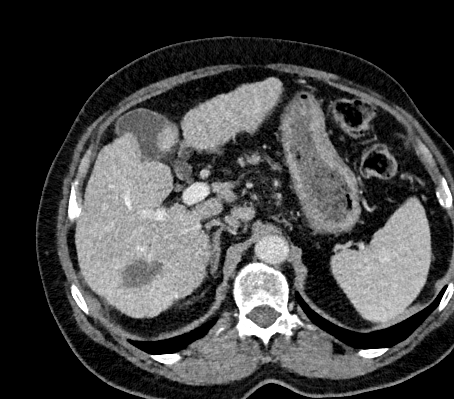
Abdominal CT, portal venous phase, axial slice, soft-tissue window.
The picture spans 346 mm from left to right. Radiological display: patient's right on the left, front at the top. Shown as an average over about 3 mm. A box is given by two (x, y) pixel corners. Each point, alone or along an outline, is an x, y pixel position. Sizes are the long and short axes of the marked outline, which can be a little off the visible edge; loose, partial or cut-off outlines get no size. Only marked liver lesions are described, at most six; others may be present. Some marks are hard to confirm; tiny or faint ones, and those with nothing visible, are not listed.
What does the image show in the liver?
This slice shows an ovoid hypoattenuating, poorly enhancing mass lesion in the right liver lobe, toward the back, about 33 by 20 mm.
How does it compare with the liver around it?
It is hypoattenuating to the liver parenchyma by about 80 HU (35 versus 115 HU).
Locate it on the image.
Its edge follows (136, 260) (143, 260) (147, 262) (157, 261) (161, 264) (161, 268) (159, 272) (148, 283) (141, 286) (126, 286) (123, 283) (123, 271) (130, 263).